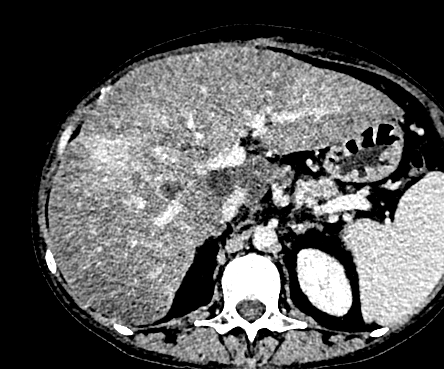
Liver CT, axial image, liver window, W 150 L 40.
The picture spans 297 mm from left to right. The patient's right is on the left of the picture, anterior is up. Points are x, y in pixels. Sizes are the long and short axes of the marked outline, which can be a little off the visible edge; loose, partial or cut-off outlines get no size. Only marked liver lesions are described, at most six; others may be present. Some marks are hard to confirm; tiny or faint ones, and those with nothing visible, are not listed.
{"findings": "This slice shows at least six marked areas, which belong to at least three liver lesions. (1a) Lobulated faintly hypoattenuating part in the right lobe, posteriorly, at (129, 309). (1b) Part mainly in the right lobe, at (146, 181). (1c) Hypoattenuating part in the liver, at (219, 185). (1d) Slightly hypoattenuating part in the right liver lobe, at (73, 163). (2) Hypoattenuating mass lesion, in the liver, at (196, 153). (3) Mildly hypoattenuating lesion, in the right liver lobe, posteriorly, at (65, 254).", "appearance": "Part 1a measures about 30 HU against about 45 HU in the liver around it. It could be a cluster of lesions or two adjacent lesions that have merged.", "impression": "Multiple liver lesions."}